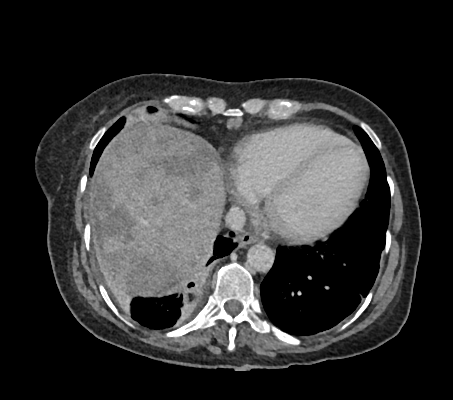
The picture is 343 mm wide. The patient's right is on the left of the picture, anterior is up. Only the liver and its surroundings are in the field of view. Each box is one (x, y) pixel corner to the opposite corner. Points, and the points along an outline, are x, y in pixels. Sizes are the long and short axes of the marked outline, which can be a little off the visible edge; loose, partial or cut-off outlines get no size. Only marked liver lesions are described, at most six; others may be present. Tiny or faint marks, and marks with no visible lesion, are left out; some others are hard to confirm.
Abdominal CT with intravenous contrast, portal venous phase, transverse slice, abdominal window (level 50, width 400 HU).
There are three marked areas on this slice; they are parts of two liver lesions. (1a) Large hypoattenuating part, mostly in the right hepatic lobe, at (139, 272). (1b) Large hypoattenuating part in the liver, at (176, 155). (2) Hypoattenuating lesion, 6 x 4 mm, in the right hepatic lobe, outline 154,198 159,201 158,203 155,204 153,202 152,200. At this size, lesion 2 is too small to characterize. Part 1a's attenuation is about 50 HU; the adjacent liver is about 75 HU. Its outline is notched, as when neighboring lesions touch.